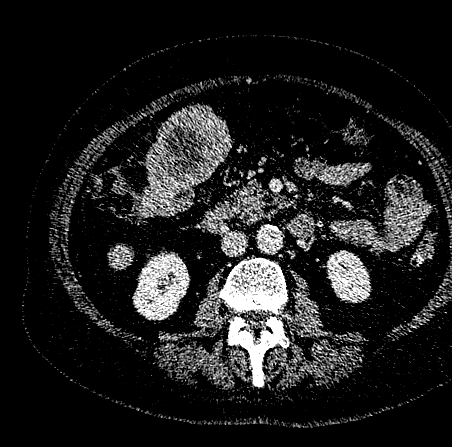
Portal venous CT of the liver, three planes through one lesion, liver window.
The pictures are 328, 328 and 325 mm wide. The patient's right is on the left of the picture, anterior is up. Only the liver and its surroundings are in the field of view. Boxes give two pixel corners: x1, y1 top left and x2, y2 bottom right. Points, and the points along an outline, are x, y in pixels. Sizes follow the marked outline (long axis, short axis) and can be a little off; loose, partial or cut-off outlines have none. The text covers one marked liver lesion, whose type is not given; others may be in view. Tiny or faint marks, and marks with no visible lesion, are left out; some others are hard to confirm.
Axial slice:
This slice shows a poorly enhancing, hypoattenuating mass lesion in the liver. It is hypoattenuating to the liver parenchyma by about 40 HU (40 versus 80 HU). Position: (195, 156).
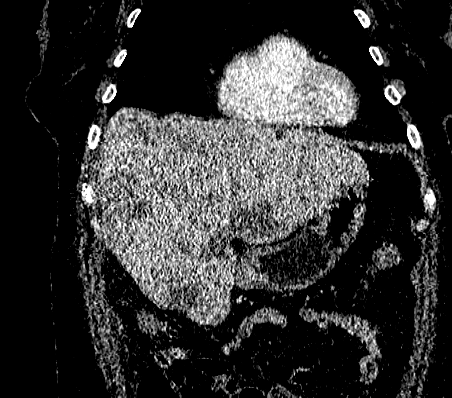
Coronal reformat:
It lies at (180, 296).
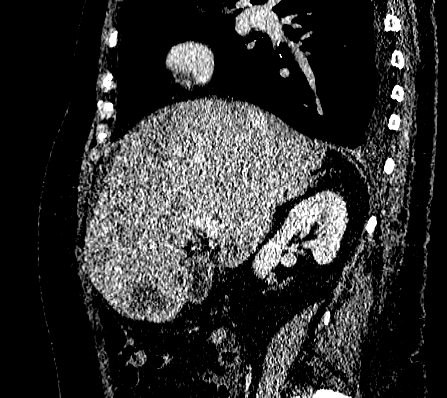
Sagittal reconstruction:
Position: (164, 300).
Conclusion: Poorly enhancing, hypoattenuating mass lesion in the liver.